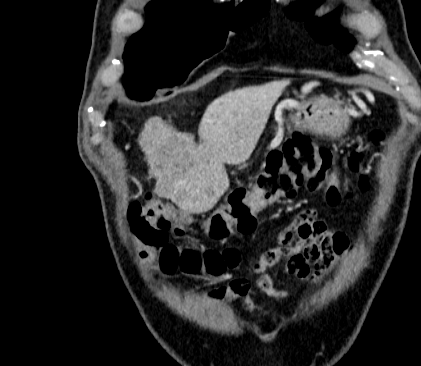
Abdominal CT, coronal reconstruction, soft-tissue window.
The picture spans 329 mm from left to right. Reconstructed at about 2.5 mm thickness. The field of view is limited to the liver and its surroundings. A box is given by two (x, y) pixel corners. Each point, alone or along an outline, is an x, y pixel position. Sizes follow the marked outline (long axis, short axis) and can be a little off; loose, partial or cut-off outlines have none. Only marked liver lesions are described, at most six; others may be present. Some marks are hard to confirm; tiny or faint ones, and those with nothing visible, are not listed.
FINDINGS: Two marked liver lesions are seen on this plane. (1) Heterogeneous lesion in the liver, at (172, 157). (2) Hypoattenuating lesion, in the left liver lobe, at (210, 193). Lesion 1 could be a cluster of lesions or two adjacent lesions that have merged.
Summary: Multiple liver lesions.